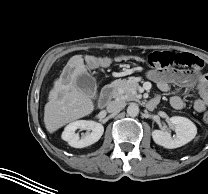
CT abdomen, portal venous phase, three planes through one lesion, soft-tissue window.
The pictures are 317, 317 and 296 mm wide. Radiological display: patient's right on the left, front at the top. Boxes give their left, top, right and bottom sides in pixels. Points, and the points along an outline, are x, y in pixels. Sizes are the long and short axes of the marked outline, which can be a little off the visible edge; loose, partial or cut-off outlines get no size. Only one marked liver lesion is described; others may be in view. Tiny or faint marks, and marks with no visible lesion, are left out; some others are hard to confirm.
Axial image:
This slice shows an oval poorly enhancing, hypoattenuating lesion in the right lobe, about 3.1 x 1.9 cm. It is hypoattenuating to the liver parenchyma by about 35 HU (60 versus 95 HU). Outline: (67, 66) (69, 66) (70, 67) (74, 67) (74, 69) (73, 70) (73, 73) (72, 74) (72, 78) (69, 83) (67, 84) (63, 84) (61, 82) (61, 76) (62, 75) (62, 72) (63, 70) (65, 68) (65, 67).
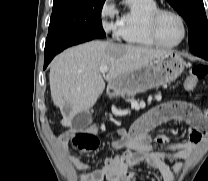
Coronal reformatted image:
2.4 x 1.9 cm. Outline: (64, 102) (69, 102) (69, 103) (71, 104) (72, 106) (72, 115) (70, 116) (65, 116) (63, 115) (61, 111) (61, 106) (62, 104) (64, 103).
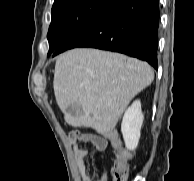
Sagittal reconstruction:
3.0 x 2.3 cm. Its edge follows (71, 102) (77, 102) (77, 103) (81, 106) (84, 112) (83, 115) (81, 115) (80, 116) (71, 116) (69, 113) (65, 111) (66, 108) (68, 107).
IMPRESSION: The lesion has a longest axial diameter of 31 mm over all slices, spans 22 mm from top to bottom and holds about 6.6 mL.